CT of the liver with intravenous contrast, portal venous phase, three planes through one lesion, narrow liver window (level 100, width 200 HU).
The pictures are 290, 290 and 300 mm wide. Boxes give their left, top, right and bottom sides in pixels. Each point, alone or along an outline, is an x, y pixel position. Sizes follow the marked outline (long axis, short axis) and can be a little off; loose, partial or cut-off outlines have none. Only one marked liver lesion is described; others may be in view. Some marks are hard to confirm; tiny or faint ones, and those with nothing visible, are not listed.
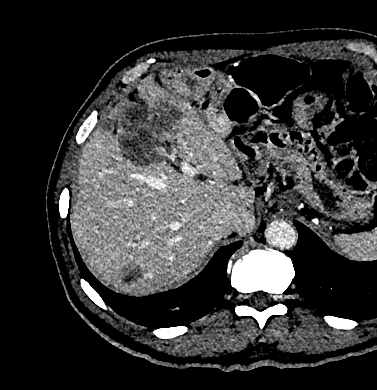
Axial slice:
There is a rounded hypoattenuating, poorly enhancing lesion in the right liver lobe, toward the back, measuring about 17 by 15 mm. It is hypoattenuating to the liver parenchyma by about 45 HU (60 versus 105 HU). Its bounding box is left=121, top=265, right=141, bottom=283.
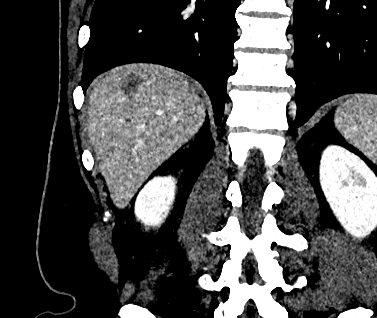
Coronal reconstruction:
18 by 16 mm. Position: left=121, top=73, right=142, bottom=95.
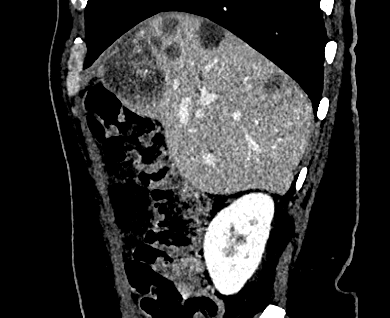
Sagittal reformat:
18 by 14 mm. It lies within left=264, top=73, right=282, bottom=93.
Summary: The lesion spans 17 mm transverse, 15 mm anteroposterior and 18 mm craniocaudal, volume about 2.3 mL.